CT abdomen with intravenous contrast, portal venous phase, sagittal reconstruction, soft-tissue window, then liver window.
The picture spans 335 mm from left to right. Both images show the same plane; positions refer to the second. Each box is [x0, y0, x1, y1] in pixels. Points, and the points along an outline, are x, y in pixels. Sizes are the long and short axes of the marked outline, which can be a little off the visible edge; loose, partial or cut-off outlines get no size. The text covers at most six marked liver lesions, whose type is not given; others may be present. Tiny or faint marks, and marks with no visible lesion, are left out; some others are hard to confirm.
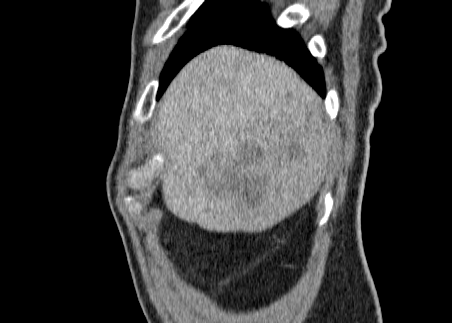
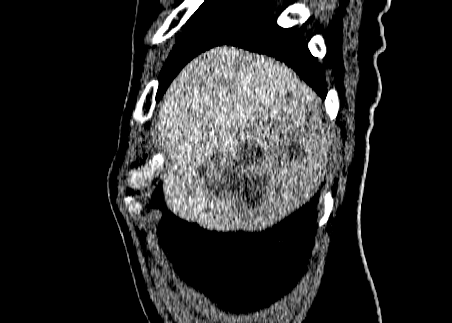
- Findings: Two focal liver lesions are marked on this plane. (1) Hypoattenuating, poorly enhancing lesion, 5.4 x 5.1 cm, in the right hepatic lobe, within [198, 139, 269, 207]. (2) Poorly enhancing, hypoattenuating focal lesion, 1.5 x 1.2 cm, in the right hepatic lobe, toward the back, within [289, 143, 304, 161].
- Appearance: Lesion 1 is hypoattenuating to the liver parenchyma by about 30 HU (50 versus 80 HU).
- Impression: Two liver lesions in the right lobe, the largest 5.4 cm on this plane.